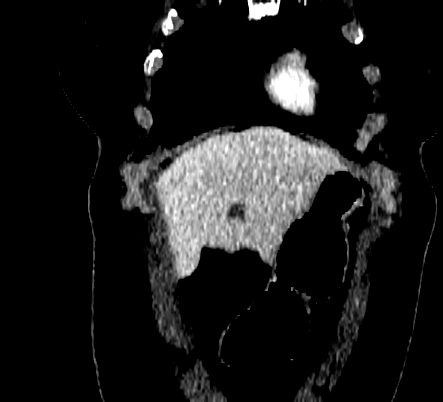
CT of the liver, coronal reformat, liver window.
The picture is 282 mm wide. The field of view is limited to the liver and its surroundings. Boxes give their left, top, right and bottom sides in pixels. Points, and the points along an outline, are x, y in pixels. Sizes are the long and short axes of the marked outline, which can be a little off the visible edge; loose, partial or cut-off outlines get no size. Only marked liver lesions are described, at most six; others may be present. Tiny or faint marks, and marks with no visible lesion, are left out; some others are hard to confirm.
A hypoattenuating focal lesion is seen in the left lobe; it measures about 13 by 11 mm on this plane. Its attenuation is about 65 HU; the adjacent liver is about 135 HU. It is well defined. It lies within left=229, top=204, right=244, bottom=222.